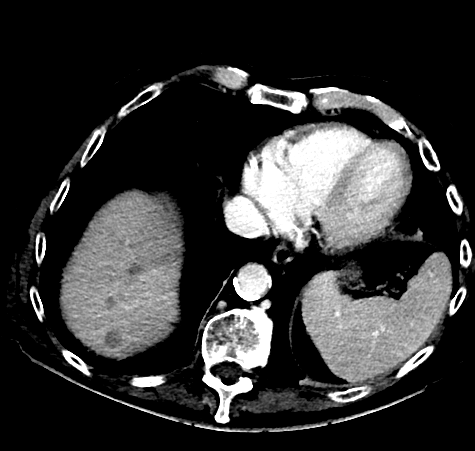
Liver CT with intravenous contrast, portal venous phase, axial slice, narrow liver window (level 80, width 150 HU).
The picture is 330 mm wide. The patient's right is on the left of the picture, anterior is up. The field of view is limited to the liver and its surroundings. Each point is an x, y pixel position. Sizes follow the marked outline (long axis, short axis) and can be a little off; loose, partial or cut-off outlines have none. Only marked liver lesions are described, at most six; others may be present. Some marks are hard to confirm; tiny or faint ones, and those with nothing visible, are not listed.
{"findings": "Three marked liver lesions are seen on this slice. (1) Hypoattenuating focal lesion, 11 by 9 mm, in the right hepatic lobe, at (134, 269). (2) Hypoattenuating lesion, 7 mm, in the right lobe, posteriorly, at (110, 301). (3) Hypoattenuating lesion in the right lobe, posteriorly, at (110, 338). Lesion 2 is too small to characterize.", "appearance": "Lesion 1's attenuation is about 60 HU; the adjacent liver is about 90 HU.", "impression": "Three liver lesions in the right lobe on this slice. All are hypoattenuating to the liver."}